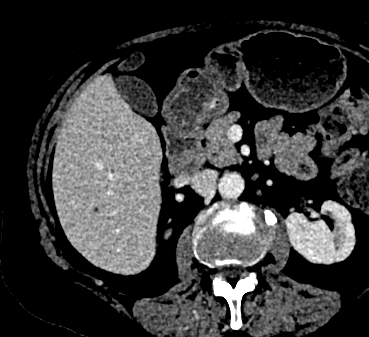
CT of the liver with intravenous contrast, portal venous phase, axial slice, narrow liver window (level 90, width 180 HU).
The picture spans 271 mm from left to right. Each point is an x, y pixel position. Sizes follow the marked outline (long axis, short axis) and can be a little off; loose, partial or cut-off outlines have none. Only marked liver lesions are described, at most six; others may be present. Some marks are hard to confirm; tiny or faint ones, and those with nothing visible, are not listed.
This slice shows a hypoattenuating focal lesion in the right hepatic lobe, about 4 mm. It is too small to characterize. Location on the image: (95, 209).